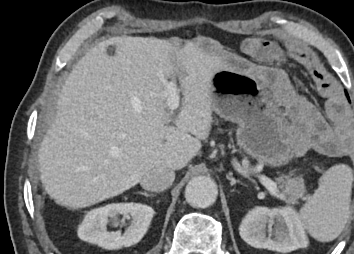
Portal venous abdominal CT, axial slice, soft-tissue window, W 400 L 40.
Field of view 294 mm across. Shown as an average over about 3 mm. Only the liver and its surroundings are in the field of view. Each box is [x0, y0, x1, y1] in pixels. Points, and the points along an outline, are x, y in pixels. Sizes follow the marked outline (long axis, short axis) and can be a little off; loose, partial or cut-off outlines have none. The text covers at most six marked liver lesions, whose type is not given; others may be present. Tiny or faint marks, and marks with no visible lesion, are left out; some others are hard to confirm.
On this image: Two focal liver lesions are marked on this slice. (1) 1.0 x 0.9 cm round hypoattenuating lesion in the liver, outline 109,45 115,46 114,55 109,55 106,52 106,48. (2) Hypoattenuating lesion, 0.3 cm, in the liver, within [163, 139, 165, 142]. At this size, lesion 2 is too small to characterize. Lesion 1 measures about -5 HU against about 105 HU in the liver around it. It is well defined.
Summary: Two liver lesions, the largest 1.0 cm on this slice.